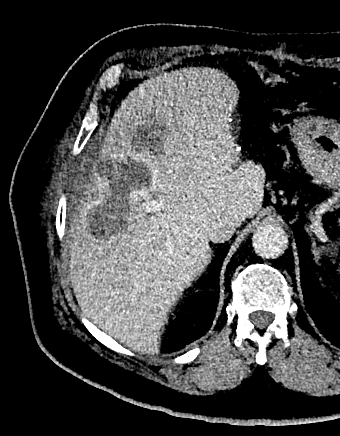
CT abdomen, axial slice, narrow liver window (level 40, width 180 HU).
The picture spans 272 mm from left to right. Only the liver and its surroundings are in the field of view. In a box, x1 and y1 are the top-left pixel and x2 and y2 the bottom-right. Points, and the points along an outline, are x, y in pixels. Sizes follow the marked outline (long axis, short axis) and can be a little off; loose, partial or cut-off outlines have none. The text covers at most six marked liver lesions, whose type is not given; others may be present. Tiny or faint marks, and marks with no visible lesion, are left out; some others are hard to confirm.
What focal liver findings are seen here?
One marked liver lesion appears as two separate parts on this slice. (1a) Hypoattenuating part in the right liver lobe, 72 x 42 mm overall, outline 102,157 112,159 130,157 136,161 144,163 151,174 150,184 147,187 134,190 129,195 132,211 128,218 126,228 105,239 95,237 87,229 88,212 108,194 107,181 100,176 91,174 92,165. (1b) Round hypoattenuating part, 32 x 28 mm, in the liver, outline 154,119 163,124 166,128 166,132 163,136 161,152 156,155 148,151 139,152 135,151 131,145 129,132 136,126.
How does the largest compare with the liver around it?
Part 1a measures about 25 HU against about 60 HU in the liver around it. It could be a cluster of lesions or two adjacent lesions that have merged.